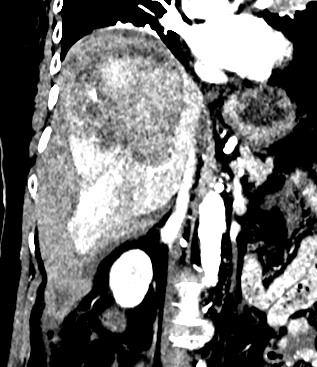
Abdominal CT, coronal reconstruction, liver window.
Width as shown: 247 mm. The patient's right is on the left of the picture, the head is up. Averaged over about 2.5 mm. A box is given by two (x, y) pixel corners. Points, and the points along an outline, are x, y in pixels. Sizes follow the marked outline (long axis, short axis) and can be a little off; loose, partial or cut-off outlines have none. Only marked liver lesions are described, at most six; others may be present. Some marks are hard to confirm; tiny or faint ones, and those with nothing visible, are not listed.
- Findings: A large heterogeneous lesion is seen mostly in the right hepatic lobe.
- Appearance: It is heterogeneous, ranging from about 35 to 105 HU.
- Position: (120, 104).
- Impression: Large heterogeneous lesion mostly in the right hepatic lobe on this plane.